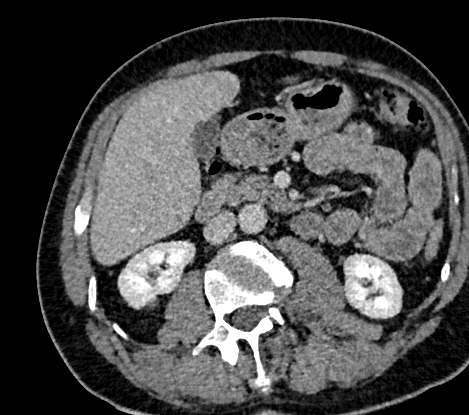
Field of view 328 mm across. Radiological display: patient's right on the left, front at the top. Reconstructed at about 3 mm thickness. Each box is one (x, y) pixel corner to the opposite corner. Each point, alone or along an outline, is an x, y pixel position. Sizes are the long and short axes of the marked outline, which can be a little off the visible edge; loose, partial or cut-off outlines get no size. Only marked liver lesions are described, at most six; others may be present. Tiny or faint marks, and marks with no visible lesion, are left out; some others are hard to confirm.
CT of the upper abdomen, portal venous phase, axial slice, abdominal window (level 60, width 360 HU).
- Findings: A hypoattenuating focal lesion is seen in the liver. This slice passes near its lower end.
- Position: (150, 176).
- Impression: Hypoattenuating focal lesion in the liver on this slice.